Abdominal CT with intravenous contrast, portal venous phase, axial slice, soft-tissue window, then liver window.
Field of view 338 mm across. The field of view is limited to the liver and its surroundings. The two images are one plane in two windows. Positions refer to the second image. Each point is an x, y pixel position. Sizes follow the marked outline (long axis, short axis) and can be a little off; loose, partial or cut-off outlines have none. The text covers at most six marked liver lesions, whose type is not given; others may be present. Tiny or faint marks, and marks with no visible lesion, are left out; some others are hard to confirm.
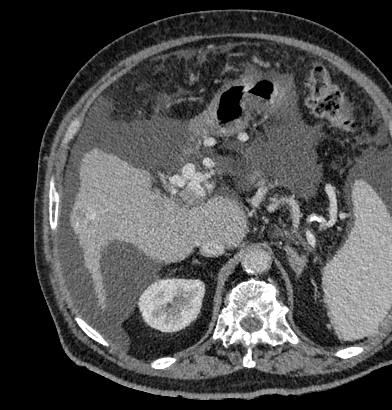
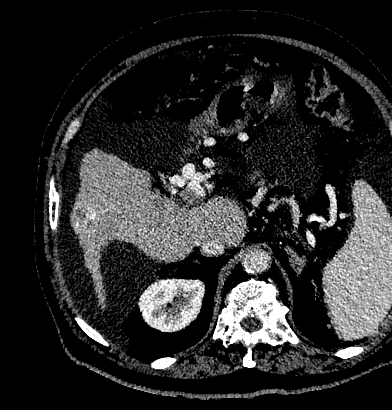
Rounded nearly isoattenuating focal lesion in the right hepatic lobe, about 24 by 22 mm.